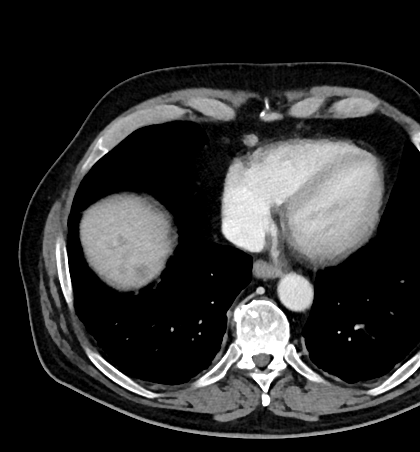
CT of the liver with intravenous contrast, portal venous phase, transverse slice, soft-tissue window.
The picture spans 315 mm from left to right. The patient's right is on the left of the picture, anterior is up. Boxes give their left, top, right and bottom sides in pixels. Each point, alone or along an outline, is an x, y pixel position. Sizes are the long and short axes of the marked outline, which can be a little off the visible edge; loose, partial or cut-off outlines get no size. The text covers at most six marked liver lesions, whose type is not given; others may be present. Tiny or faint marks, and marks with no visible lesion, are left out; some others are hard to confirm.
FINDINGS: There is a hypoattenuating lesion in the right lobe, measuring about 12 by 10 mm. It measures about 65 HU against about 100 HU in the liver around it. Its bounding box is left=134, top=265, right=148, bottom=278.
IMPRESSION: Hypoattenuating lesion in the right lobe, 1.2 cm on this slice.